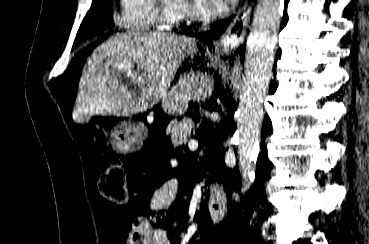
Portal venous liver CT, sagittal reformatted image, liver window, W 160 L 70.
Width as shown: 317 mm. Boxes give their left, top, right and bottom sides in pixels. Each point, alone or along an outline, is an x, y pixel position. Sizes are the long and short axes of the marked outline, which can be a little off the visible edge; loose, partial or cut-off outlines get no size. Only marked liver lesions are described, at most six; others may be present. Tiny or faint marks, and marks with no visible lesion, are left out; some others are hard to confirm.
{"findings": "There is an oval mildly hypoattenuating lesion in the left hepatic lobe, measuring about 58 by 44 mm.", "appearance": "Its attenuation is about 75 HU; the adjacent liver is about 90 HU. It is partially enhancing, ranging from about 35 to 105 HU.", "position": "(119, 49) (128, 51) (130, 56) (137, 58) (138, 61) (143, 61) (152, 70) (155, 97) (148, 104) (124, 104) (121, 106) (115, 104) (108, 97) (99, 67) (103, 54) (112, 54) (113, 51).", "impression": "Oval mildly hypoattenuating lesion in the left hepatic lobe, up to 5.8 cm here."}